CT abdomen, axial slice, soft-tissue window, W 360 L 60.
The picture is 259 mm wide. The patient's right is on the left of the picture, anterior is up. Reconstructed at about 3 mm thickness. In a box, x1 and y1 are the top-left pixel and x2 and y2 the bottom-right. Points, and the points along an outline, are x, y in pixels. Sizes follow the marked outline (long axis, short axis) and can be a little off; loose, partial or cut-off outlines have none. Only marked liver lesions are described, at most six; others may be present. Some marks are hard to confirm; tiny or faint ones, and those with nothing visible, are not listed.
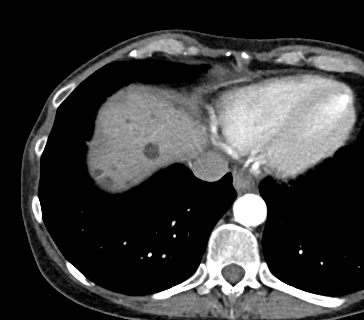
Findings: This slice shows three marked liver lesions. (1) 12 by 11 mm round hypoattenuating lesion in the liver, within x1=144 y1=143 x2=158 y2=159. (2) 6 mm hypoattenuating lesion in the right hepatic lobe, subcapsular, within x1=94 y1=169 x2=101 y2=175. (3) Hypoattenuating focal lesion in the right lobe, at (107, 182). Lesion 2 is too small to characterize. Lesion 1's attenuation is about 5 HU; the adjacent liver is about 85 HU. It is well circumscribed.
Conclusion: Multiple liver lesions, up to 1.2 cm here. All are hypoattenuating to the liver.